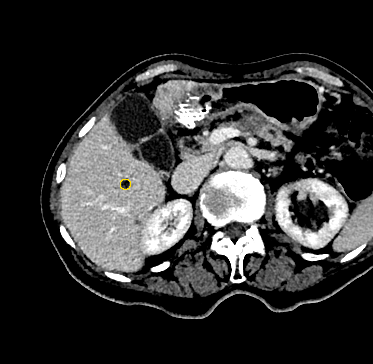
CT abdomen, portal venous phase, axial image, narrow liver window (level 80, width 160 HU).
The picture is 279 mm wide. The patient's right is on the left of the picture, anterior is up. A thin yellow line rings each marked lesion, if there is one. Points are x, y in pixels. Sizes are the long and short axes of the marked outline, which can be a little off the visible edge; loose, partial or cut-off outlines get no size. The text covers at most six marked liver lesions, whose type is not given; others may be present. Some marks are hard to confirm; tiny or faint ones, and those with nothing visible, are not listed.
- Findings: There is a hypoattenuating focal lesion in the right hepatic lobe, measuring about 7 mm. At this size it is too small to characterize.
- Impression: Hypoattenuating focal lesion in the right hepatic lobe, up to 7 mm here.